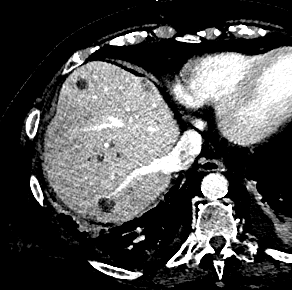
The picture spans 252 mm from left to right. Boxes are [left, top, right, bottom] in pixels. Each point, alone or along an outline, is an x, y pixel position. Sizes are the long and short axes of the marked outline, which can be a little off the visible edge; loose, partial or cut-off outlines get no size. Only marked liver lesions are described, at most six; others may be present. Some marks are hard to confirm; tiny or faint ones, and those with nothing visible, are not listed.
CT abdomen, portal venous phase, transverse slice, liver window.
Four marked liver lesions are seen on this slice. (1) 15 x 13 mm rounded hypoattenuating focal lesion in the right lobe, posteriorly, outline 103,198 110,199 114,203 112,209 108,212 101,212 98,208 98,202 100,199. (2) 11 x 10 mm rounded hypoattenuating lesion in the right lobe, anteriorly, outline 78,79 83,79 86,81 87,86 84,89 80,89 77,87 76,82. (3) 10 x 7 mm hypoattenuating lesion in the liver, outline 143,81 150,86 151,89 149,91 144,90. (4) Hypoattenuating focal lesion, in the right hepatic lobe, at (100, 158). It is larger on the slices below. Lesion 1 measures about 40 HU against about 105 HU in the liver around it. Its margin is well defined.